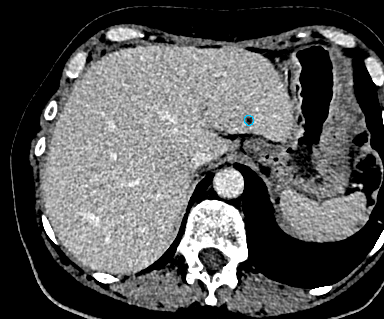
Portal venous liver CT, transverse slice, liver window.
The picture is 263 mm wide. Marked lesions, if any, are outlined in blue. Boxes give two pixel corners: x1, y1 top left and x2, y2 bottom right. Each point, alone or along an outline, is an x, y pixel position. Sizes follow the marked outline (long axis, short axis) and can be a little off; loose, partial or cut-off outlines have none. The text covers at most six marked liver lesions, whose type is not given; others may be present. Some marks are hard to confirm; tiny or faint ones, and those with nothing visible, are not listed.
This slice shows a hypoattenuating focal lesion in the left lobe, about 6 mm. At this size it is too small to characterize.